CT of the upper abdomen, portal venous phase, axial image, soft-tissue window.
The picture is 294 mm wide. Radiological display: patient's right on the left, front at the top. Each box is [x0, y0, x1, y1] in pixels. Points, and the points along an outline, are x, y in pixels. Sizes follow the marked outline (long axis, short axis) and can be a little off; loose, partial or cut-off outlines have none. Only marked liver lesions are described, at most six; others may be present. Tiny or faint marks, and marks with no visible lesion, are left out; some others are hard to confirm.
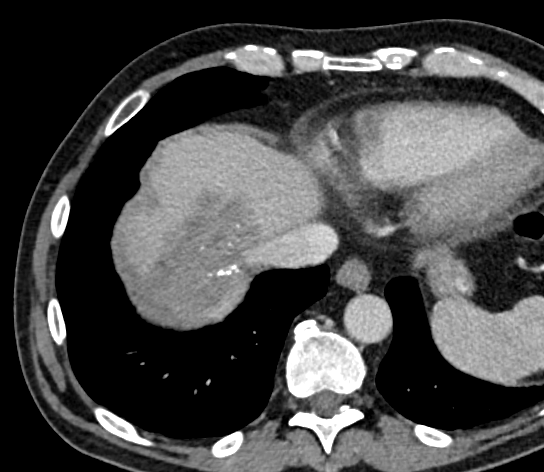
On this image: This slice shows a hypoattenuating mass lesion mostly in the right hepatic lobe, about 78 by 46 mm. Its attenuation is about 60 HU; the adjacent liver is about 100 HU. Its bounding box is [148, 190, 260, 319].
Impression: Hypoattenuating mass lesion mostly in the right hepatic lobe, up to 7.8 cm here.